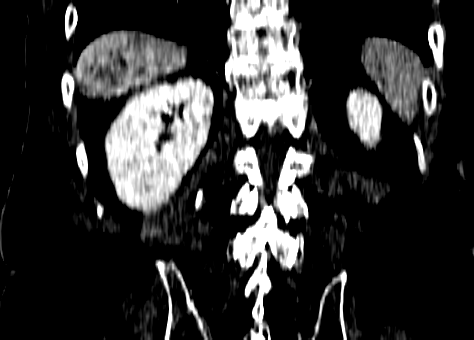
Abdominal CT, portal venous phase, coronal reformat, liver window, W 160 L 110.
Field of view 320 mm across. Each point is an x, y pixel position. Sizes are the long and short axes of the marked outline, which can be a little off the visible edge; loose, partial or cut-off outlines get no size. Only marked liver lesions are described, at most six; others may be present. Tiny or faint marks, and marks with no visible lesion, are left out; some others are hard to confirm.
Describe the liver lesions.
There is a hypoattenuating focal lesion in the right lobe.
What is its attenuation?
It measures about 85 HU against about 115 HU in the liver around it.
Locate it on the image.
Position: (111, 72).